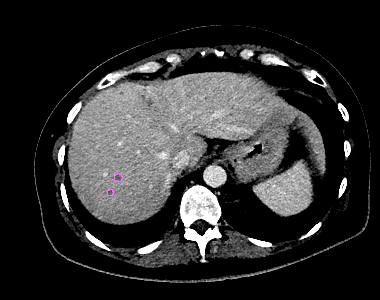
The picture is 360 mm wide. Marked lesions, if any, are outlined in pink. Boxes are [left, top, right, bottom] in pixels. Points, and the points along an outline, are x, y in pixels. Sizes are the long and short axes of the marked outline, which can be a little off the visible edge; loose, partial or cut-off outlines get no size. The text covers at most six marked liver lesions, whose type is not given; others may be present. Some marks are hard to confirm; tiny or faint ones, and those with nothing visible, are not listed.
Abdominal CT, portal venous phase, transverse slice, liver window, W 160 L 90.
FINDINGS: Two focal liver lesions are marked on this slice. (1) Hypoattenuating lesion, 7 mm, in the right liver lobe, at (118, 177). (2) 5 mm hypoattenuating lesion in the right lobe, toward the back, at (110, 192). Both are too small to characterize.
IMPRESSION: Multiple liver lesions in the right lobe, up to 7 mm here.